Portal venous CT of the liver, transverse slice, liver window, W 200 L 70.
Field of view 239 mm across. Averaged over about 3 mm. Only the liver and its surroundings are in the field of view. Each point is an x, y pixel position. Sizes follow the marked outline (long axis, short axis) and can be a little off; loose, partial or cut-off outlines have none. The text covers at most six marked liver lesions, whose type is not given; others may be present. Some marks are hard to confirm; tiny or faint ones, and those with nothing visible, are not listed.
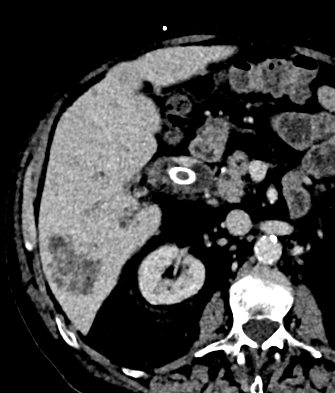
Findings: Oval hypoattenuating lesion in the right hepatic lobe, toward the back, about 49 x 34 mm. Its attenuation is about 60 HU; the adjacent liver is about 105 HU. It enhances only in part, measuring from about 35 to 90 HU.
IMPRESSION: Oval hypoattenuating lesion in the right hepatic lobe, 4.9 cm on this slice.